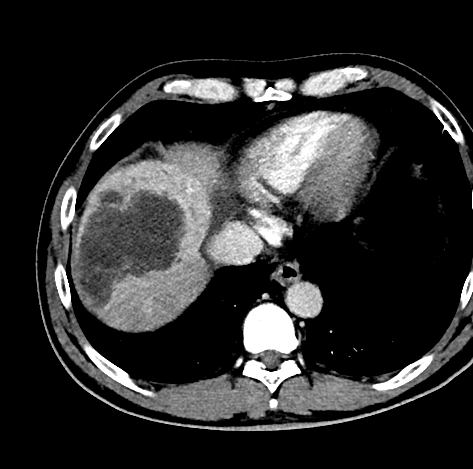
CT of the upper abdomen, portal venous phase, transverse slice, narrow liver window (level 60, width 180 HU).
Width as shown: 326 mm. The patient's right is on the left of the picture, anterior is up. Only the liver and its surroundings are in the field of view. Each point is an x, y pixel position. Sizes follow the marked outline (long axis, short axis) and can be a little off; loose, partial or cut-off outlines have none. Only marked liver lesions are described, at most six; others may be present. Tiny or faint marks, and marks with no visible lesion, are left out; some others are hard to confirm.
Description: Hypoattenuating focal lesion mostly in the right hepatic lobe, about 89 x 69 mm. It measures about 20 HU against about 85 HU in the liver around it. It is well defined.
Conclusion: Hypoattenuating focal lesion, 8.9 cm, mostly in the right hepatic lobe.